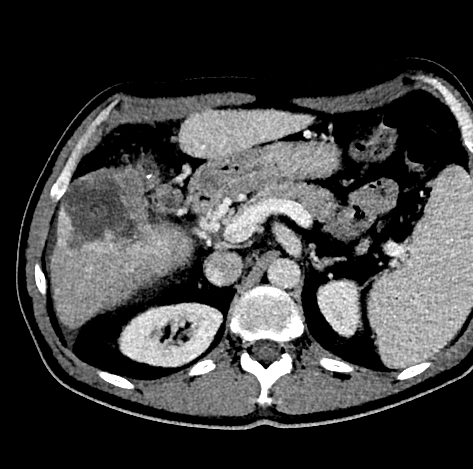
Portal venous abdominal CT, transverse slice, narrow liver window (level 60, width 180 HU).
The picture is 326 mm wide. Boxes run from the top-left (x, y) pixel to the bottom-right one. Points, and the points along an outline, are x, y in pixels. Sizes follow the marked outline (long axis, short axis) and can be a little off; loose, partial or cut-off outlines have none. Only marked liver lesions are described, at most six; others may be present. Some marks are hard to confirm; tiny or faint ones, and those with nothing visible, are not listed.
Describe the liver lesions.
This slice shows a large poorly enhancing, hypoattenuating lesion in the right hepatic lobe.
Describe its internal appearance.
It is hypoattenuating to the liver parenchyma by about 45 HU (35 versus 80 HU).
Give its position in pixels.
Location on the image: (103, 205).